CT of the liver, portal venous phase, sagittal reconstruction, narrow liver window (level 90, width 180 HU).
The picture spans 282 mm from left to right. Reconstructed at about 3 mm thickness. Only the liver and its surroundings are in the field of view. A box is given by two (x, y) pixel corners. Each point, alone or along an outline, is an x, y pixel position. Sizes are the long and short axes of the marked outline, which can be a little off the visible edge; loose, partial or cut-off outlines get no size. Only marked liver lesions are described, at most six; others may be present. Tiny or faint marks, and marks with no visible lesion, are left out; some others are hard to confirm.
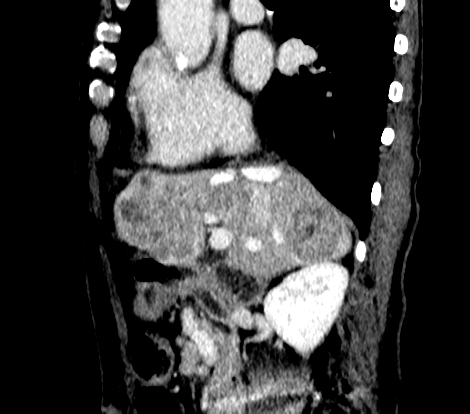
FINDINGS: Two marked liver lesions are seen on this plane. (1) 56 by 41 mm heterogeneously enhancing mass lesion in the liver, within (118, 173)-(193, 258). (2) 34 by 31 mm round mildly hypoattenuating lesion in the right lobe, within (287, 203)-(339, 258). Lesion 1's values run from about 65 to 120 HU.
Conclusion: Multiple liver lesions, up to 5.6 cm here.